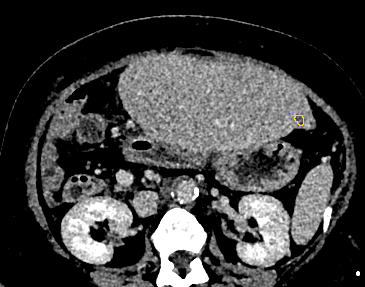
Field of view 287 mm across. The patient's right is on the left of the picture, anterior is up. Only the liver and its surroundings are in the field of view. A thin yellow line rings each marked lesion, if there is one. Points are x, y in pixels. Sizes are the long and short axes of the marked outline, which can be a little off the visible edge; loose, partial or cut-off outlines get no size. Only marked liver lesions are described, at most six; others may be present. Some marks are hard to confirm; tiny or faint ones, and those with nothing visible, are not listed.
Portal venous abdominal CT, transverse slice, liver window, W 150 L 70.
FINDINGS: A hypoattenuating lesion is seen in the liver; it measures about 8 x 5 mm on this slice.
IMPRESSION: Hypoattenuating lesion, 8 mm, in the liver.